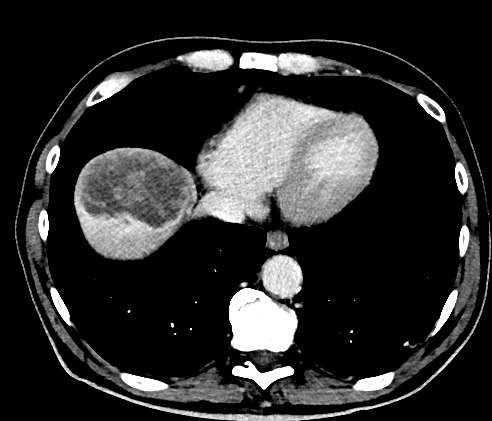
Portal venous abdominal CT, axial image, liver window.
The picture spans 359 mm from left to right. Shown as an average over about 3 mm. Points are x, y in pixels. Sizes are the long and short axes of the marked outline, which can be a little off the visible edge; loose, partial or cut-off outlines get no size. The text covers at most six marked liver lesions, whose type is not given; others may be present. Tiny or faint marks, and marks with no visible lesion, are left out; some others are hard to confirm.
- Findings: This slice shows a large poorly enhancing, hypoattenuating lesion mostly in the right hepatic lobe.
- Appearance: Its attenuation is about 55 HU; the adjacent liver is about 105 HU.
- Position: (127, 179).
- Impression: Large poorly enhancing, hypoattenuating lesion mostly in the right hepatic lobe.